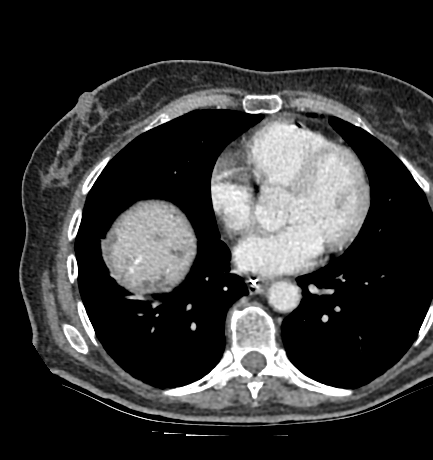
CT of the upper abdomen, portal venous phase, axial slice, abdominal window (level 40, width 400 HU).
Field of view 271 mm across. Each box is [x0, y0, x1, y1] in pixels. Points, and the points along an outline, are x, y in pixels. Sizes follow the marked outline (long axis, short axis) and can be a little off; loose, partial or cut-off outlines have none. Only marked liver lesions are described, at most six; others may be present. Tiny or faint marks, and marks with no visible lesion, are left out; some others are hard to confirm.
On this image: Three marked liver lesions are seen on this slice. (1) Hypoattenuating, poorly enhancing lesion in the right lobe, abutting the liver capsule, at (160, 282). (2) 7 by 4 mm hypoattenuating lesion in the right liver lobe, within [172, 250, 183, 256]. (3) Hypoattenuating focal lesion, 6 mm, in the right liver lobe, within [153, 234, 161, 241]. At this size, lesions 2 and 3 are too small to characterize. Lesion 1's attenuation is about 45 HU; the adjacent liver is about 115 HU.
Summary: Multiple liver lesions in the right lobe. All are hypoattenuating to the liver.